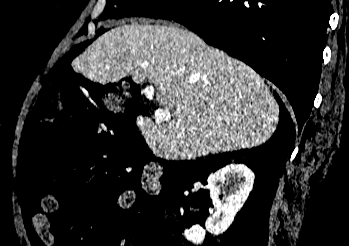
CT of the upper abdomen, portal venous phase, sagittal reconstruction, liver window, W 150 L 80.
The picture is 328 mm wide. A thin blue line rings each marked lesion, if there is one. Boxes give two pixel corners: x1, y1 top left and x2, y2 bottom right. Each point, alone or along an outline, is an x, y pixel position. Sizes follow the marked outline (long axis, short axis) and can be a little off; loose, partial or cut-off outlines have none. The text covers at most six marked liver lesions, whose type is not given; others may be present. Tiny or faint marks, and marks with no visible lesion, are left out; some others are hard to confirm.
Description: No marked lesion here. Liver attenuation is about 100 HU.